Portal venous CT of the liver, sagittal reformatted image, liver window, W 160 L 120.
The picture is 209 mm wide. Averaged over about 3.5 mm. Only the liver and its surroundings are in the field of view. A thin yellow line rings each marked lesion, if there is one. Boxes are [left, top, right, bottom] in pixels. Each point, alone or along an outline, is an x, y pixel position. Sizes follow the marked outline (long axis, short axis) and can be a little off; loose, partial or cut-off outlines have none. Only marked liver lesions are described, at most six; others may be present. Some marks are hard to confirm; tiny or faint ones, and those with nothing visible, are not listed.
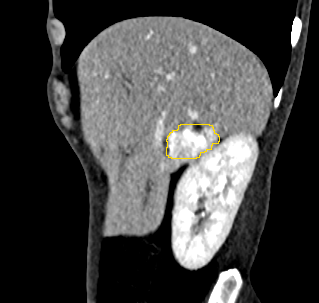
There is an oval hyperattenuating lesion in the right lobe, measuring about 36 by 23 mm. It is hyperattenuating to the liver parenchyma by about 50 HU (180 versus 130 HU). It is heterogeneous.